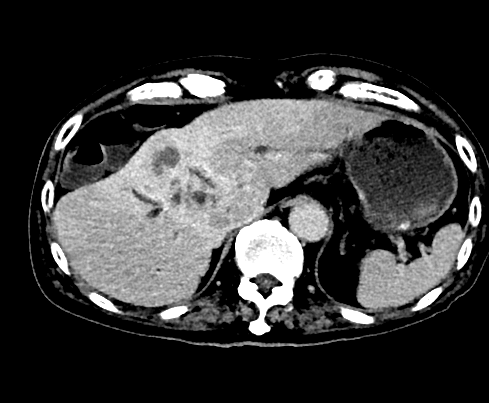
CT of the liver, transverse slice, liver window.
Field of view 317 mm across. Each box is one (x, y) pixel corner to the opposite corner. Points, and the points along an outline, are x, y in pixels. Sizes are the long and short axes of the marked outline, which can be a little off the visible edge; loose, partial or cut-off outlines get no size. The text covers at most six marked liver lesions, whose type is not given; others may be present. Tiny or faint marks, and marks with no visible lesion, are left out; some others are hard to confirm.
- Findings: This slice shows at least four marked areas that join into one lesion outside it. (1a) Hypoattenuating part, mostly in the right hepatic lobe, at (199, 193). (1b) Faintly hypoattenuating part in the liver, at (227, 162). (1c) 21 x 17 mm hypoattenuating part mostly in the right hepatic lobe, within (151, 145) to (180, 174). (1d) Mildly hypoattenuating part in the liver, at (222, 218).
- Appearance: Part 1a measures about 80 HU against about 110 HU in the liver around it. It is heterogeneous, ranging from about 40 to 110 HU.